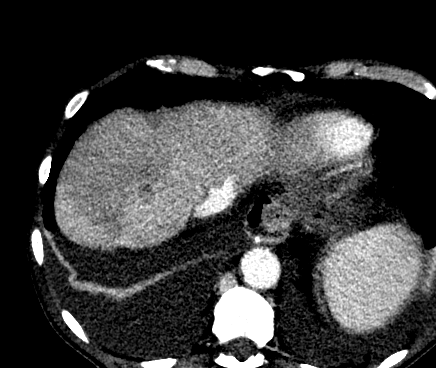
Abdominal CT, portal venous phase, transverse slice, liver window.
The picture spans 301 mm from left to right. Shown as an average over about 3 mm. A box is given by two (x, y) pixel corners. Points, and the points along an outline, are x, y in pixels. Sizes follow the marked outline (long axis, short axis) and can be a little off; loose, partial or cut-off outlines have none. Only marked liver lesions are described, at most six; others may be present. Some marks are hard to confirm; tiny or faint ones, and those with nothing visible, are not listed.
On this image: Large mildly hypoattenuating lesion mainly in the right lobe. It is hypoattenuating to the liver parenchyma by about 15 HU (85 versus 100 HU). Its outline is notched, as when neighboring lesions touch. It lies at (108, 178).
Impression: Large mildly hypoattenuating lesion mainly in the right lobe.